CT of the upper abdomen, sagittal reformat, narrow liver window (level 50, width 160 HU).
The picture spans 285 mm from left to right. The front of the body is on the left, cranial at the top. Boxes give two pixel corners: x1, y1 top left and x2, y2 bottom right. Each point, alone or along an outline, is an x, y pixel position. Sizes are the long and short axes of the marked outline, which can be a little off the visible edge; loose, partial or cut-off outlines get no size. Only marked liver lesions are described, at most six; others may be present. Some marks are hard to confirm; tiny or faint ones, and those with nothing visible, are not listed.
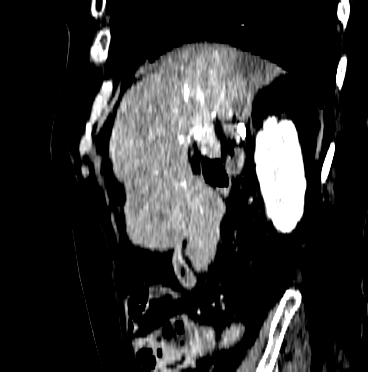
Description: This plane shows a hypoattenuating lesion in the liver, subcapsular. It is hypoattenuating to the liver parenchyma by about 35 HU (20 versus 55 HU). It lies at (250, 67).
Summary: Hypoattenuating lesion in the liver.